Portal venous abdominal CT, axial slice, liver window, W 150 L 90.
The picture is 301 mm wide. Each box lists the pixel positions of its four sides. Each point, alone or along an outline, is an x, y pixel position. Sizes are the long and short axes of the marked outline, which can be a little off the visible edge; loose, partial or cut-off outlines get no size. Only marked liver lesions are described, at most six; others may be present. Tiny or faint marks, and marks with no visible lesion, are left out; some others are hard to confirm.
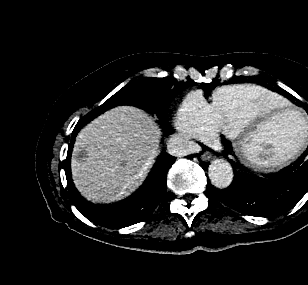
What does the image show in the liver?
A hypoattenuating focal lesion is seen in the right hepatic lobe; it measures about 14 by 11 mm on this slice.
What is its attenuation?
It measures about 75 HU against about 110 HU in the liver around it.
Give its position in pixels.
Its bounding box is left=75, top=148, right=87, bottom=160.